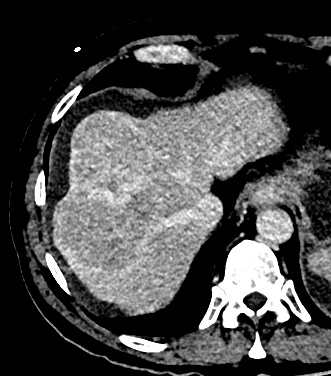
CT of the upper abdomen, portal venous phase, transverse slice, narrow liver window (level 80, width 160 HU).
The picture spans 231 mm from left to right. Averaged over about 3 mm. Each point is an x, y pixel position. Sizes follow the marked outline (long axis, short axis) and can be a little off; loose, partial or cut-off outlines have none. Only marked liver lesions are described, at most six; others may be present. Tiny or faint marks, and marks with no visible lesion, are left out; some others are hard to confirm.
Findings: Hypoattenuating mass lesion in the right liver lobe, about 69 x 51 mm. Its attenuation is about 90 HU; the adjacent liver is about 110 HU. It lies at (105, 236).
Summary: Hypoattenuating mass lesion in the right liver lobe, up to 6.9 cm here.